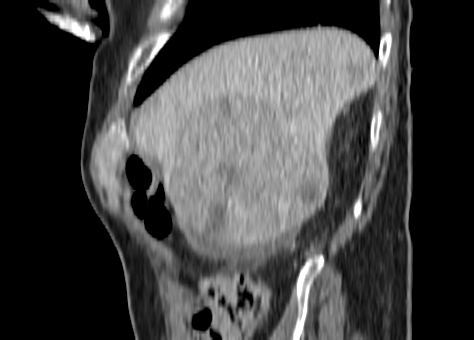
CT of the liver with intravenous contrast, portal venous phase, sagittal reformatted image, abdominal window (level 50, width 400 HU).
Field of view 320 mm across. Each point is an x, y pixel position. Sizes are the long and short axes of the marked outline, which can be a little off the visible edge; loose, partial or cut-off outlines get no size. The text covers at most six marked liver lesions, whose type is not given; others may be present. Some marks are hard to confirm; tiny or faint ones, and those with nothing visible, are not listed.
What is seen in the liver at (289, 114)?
Hypoattenuating focal lesion in the right hepatic lobe.
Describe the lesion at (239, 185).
Large hypoattenuating lesion in the right hepatic lobe. It is hypoattenuating to the liver parenchyma by about 35 HU (90 versus 125 HU). It is partially enhancing, ranging from about 35 to 115 HU.
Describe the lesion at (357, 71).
Hypoattenuating lesion in the right liver lobe, posteriorly, about 19 x 16 mm. Its attenuation is about 85 HU; the adjacent liver is about 120 HU.